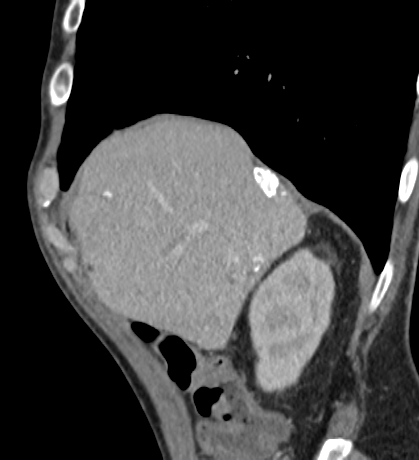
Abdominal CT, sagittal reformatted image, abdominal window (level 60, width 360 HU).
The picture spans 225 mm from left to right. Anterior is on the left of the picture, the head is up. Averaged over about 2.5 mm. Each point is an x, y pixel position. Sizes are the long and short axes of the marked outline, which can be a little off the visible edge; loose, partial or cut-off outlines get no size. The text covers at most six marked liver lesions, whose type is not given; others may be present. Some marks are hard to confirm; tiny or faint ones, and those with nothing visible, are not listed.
On this image: A markedly hyperattenuating lesion is seen in the right hepatic lobe, subcapsular; it measures about 1.7 x 1.4 cm on this plane. A markedly hyperattenuating focus of over 300 HU lies within it.
Conclusion: Markedly hyperattenuating lesion, 1.7 cm, in the right hepatic lobe.